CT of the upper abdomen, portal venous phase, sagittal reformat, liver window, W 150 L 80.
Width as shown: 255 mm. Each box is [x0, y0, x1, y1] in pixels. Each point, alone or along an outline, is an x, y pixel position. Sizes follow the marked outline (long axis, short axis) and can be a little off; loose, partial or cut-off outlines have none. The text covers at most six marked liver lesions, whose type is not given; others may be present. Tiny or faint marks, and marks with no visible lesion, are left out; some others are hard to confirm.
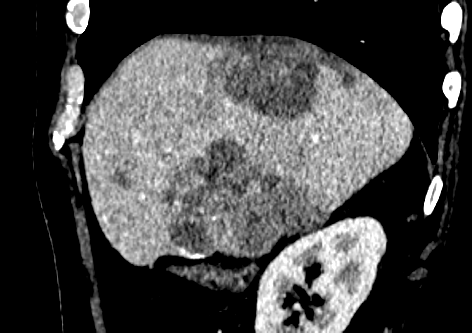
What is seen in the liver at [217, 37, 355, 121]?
Lobulated poorly enhancing, hypoattenuating lesion in the right hepatic lobe, about 7.6 x 4.5 cm overall. It is hypoattenuating to the liver parenchyma by about 40 HU (60 versus 100 HU). Its outline is notched, as when neighboring lesions touch.
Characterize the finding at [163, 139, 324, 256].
Hypoattenuating mass in the right hepatic lobe, abutting the liver capsule, about 8.8 x 6.3 cm. Its attenuation is about 70 HU; the adjacent liver is about 100 HU. It shows heterogeneous contrast enhancement, from about 40 to 100 HU.
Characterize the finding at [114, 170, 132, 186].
Rounded hypoattenuating, poorly enhancing focal lesion in the right hepatic lobe, toward the front, about 1.1 x 0.9 cm. Its attenuation is about 60 HU; the adjacent liver is about 100 HU.